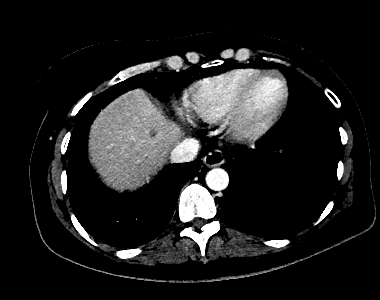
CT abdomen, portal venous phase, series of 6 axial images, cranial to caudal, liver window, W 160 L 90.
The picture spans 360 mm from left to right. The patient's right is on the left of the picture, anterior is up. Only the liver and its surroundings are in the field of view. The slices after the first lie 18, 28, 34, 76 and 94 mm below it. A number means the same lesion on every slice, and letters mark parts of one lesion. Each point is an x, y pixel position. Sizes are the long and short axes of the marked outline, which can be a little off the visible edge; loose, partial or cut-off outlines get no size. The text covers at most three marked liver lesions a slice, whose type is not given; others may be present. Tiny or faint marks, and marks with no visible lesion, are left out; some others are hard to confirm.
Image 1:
(1) Hypoattenuating focal lesion in the liver, about 0.8 cm. It is too small to characterize. Location on the image: (152, 133).
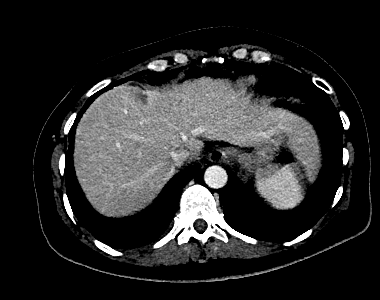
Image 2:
(2) There is a hypoattenuating lesion in the liver, measuring about 1.5 x 1.2 cm. Its attenuation is about 70 HU; the adjacent liver is about 105 HU.
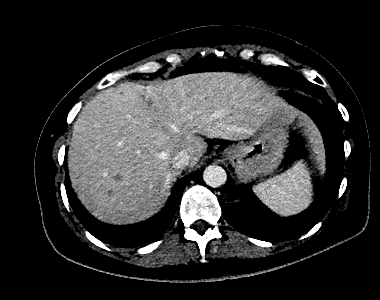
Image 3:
Two marked liver lesions are seen on this slice. (3) 0.7 cm hypoattenuating lesion in the right lobe, at (118, 177). (4) 0.5 cm hypoattenuating focal lesion in the right liver lobe, posteriorly, at (110, 192). At this size, both are too small to characterize.
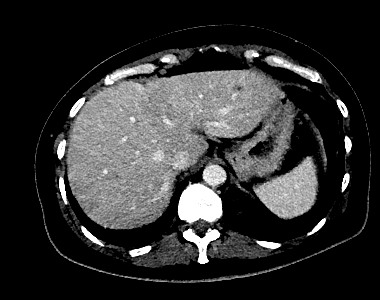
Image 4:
(5) A hypoattenuating lesion is seen in the left lobe; it measures about 0.9 x 0.6 cm on this slice. It is too small to characterize. It lies at (237, 87).
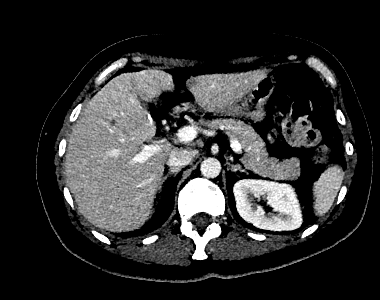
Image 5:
(6) A hypoattenuating focal lesion is seen in the right lobe; it measures about 0.4 cm on this slice. At this size it is too small to characterize. Position: (112, 122).
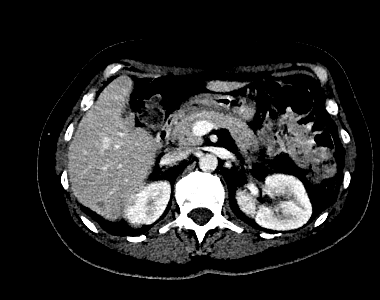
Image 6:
This slice shows two marked liver lesions. (7) 1.2 x 1.0 cm rounded hypoattenuating, poorly enhancing focal lesion in the right liver lobe, anteriorly, at (126, 113). (8) 0.8 cm hypoattenuating lesion in the right lobe, posteriorly, at (100, 205). At this size, lesion 8 is too small to characterize. Lesion 7 measures about 55 HU against about 105 HU in the liver around it.
Impression: Eight marked liver lesions are seen on these slices in both lobes. The largest has a longest axial diameter of 15 mm over all slices, spans 14 mm from top to bottom and holds about 1.2 mL.